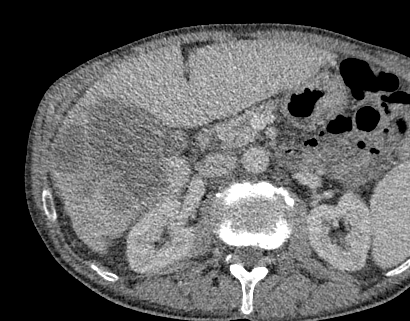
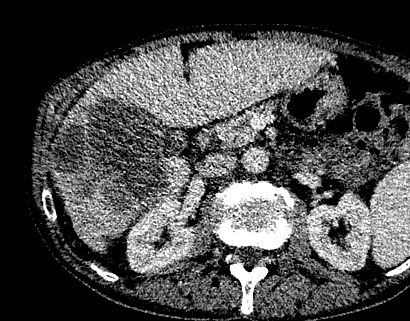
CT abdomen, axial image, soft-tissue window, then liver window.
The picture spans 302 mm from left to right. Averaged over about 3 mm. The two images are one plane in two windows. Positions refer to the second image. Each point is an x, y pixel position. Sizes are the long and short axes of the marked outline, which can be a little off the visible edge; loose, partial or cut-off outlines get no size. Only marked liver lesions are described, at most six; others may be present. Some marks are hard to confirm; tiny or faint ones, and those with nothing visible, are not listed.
Findings: A hypoattenuating lesion is seen in the right hepatic lobe; it measures about 92 x 78 mm on this slice. Its attenuation is about 40 HU; the adjacent liver is about 80 HU.
Summary: Hypoattenuating lesion, 9.2 cm, in the right hepatic lobe.